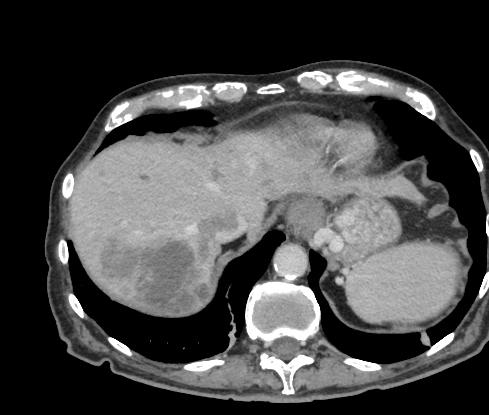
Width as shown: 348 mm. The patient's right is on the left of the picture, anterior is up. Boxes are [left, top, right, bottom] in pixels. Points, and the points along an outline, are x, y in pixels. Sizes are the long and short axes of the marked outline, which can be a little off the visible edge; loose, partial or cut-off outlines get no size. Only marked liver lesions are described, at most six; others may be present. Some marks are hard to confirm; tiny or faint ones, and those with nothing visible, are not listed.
CT of the upper abdomen, portal venous phase, transverse slice, abdominal window (level 40, width 400 HU).
Findings: This slice shows three marked areas, which belong to two liver lesions. (1) Hypoattenuating mass, 82 x 53 mm, in the right hepatic lobe, outline 110,239 115,239 119,243 132,248 142,248 160,240 185,242 196,256 196,263 200,271 200,280 209,286 209,295 192,309 181,313 156,310 136,300 124,291 124,288 128,284 125,280 109,279 102,274 101,254. (2a) Hypoattenuating part, 26 x 13 mm, in the liver, outline 228,214 232,214 234,216 235,224 229,224 225,226 224,229 218,230 206,238 200,228 201,223 210,218 221,217. (2b) Hypoattenuating part in the right liver lobe, at (203, 251). Lesion 1 measures about 45 HU against about 105 HU in the liver around it. It enhances only in part, measuring from about 20 to 80 HU.
Conclusion: Multiple liver lesions, up to 8.2 cm here. All are hypoattenuating to the liver.